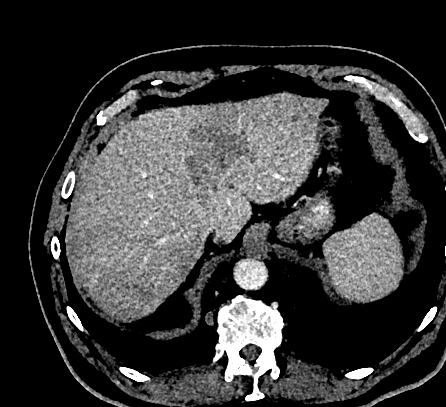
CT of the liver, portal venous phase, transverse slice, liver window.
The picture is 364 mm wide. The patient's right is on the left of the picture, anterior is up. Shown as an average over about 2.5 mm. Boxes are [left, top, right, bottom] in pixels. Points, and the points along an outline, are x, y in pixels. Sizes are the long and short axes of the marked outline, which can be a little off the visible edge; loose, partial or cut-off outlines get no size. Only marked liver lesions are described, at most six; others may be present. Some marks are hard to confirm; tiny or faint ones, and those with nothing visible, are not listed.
This slice shows at least two marked liver lesions. (1) Hypoattenuating mass mainly in the left lobe, 64 x 57 mm overall, within [185, 111, 254, 188]. (2) 6 mm hypoattenuating focal lesion in the left liver lobe, within [291, 115, 297, 121]. Lesion 1's attenuation is about 65 HU; the adjacent liver is about 85 HU. It may consist of adjoining lesions.